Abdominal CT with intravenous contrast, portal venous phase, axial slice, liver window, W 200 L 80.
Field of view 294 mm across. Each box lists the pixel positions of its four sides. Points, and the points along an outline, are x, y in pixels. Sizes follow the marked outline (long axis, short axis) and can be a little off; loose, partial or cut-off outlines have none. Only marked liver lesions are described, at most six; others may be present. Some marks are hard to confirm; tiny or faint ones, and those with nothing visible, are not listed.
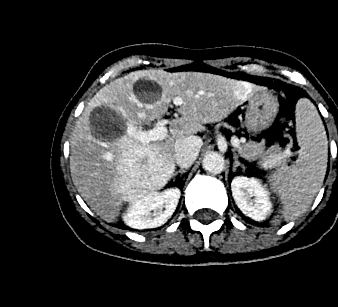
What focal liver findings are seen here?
This slice shows four marked liver lesions. (1) Faintly hyperattenuating mass lesion mainly in the right lobe, at (146, 168). (2) 35 by 30 mm round poorly enhancing, hypoattenuating mass in the right liver lobe, outline (100, 106) (106, 106) (117, 111) (121, 114) (125, 120) (126, 125) (125, 132) (114, 140) (111, 141) (101, 140) (94, 137) (91, 134) (89, 126) (89, 115) (94, 108). (3) Hypoattenuating lesion, 26 by 21 mm, in the liver, outline (142, 78) (151, 80) (158, 84) (160, 87) (161, 89) (160, 97) (156, 101) (152, 103) (146, 103) (140, 101) (136, 97) (133, 90) (133, 86) (137, 80). (4) Hyperattenuating lesion in the left lobe, at (242, 90).
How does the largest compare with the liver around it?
Lesion 1 is hyperattenuating to the liver parenchyma by about 15 HU (130 versus 115 HU).